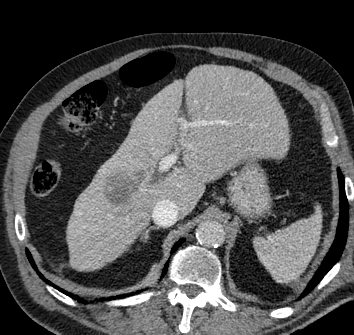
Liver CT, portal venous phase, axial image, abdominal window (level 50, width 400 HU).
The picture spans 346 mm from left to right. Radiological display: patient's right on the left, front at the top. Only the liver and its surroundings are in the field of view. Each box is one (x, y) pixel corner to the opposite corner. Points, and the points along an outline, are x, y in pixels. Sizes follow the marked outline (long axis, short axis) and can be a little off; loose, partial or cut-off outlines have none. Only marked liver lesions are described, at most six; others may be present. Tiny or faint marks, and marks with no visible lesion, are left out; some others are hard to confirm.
{"findings": "There is a rounded poorly enhancing, hypoattenuating mass in the liver. It is larger on the slices above.", "appearance": "Its attenuation is about 45 HU; the adjacent liver is about 100 HU.", "position": "It lies at (119, 189).", "impression": "Rounded poorly enhancing, hypoattenuating mass in the liver."}